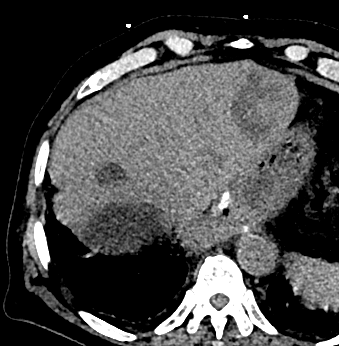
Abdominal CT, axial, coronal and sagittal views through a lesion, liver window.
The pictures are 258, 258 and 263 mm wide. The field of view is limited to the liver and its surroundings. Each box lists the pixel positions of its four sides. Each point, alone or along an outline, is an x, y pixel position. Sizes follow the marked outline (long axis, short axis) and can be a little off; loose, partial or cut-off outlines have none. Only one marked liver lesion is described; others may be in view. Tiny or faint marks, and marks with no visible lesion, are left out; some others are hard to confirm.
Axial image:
Lesion in the right liver lobe, about 25 by 19 mm. It lies within left=94, top=162, right=126, bottom=186.
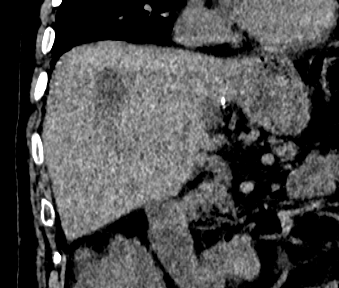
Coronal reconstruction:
39 by 25 mm. Position: left=94, top=67, right=126, bottom=117.
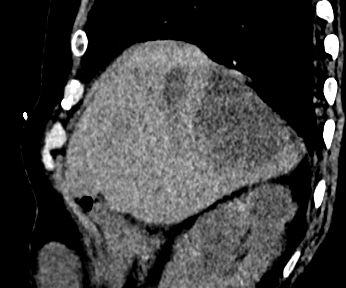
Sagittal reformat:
39 by 18 mm. It lies within left=161, top=67, right=186, bottom=117.
Impression: The lesion is 2.5 x 2.1 x 3.9 cm in extent (transverse x anteroposterior x craniocaudal), about 9.7 mL.